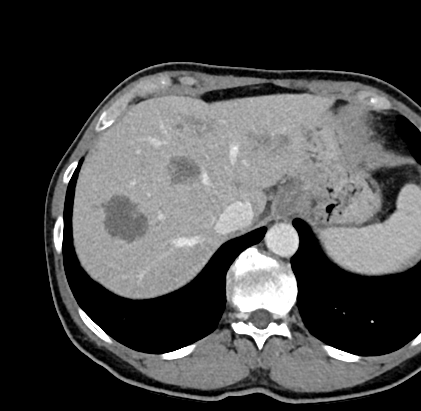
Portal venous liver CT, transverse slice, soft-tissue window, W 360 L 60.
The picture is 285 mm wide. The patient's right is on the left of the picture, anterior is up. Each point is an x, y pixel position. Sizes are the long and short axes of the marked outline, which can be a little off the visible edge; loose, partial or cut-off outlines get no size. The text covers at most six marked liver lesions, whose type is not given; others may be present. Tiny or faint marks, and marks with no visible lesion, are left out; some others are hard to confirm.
- Findings: Four marked liver lesions are seen on this slice. (1) Hypoattenuating lesion, 34 x 27 mm, in the right lobe, at (122, 219). (2) Poorly enhancing, hypoattenuating lesion, in the liver, at (182, 169). This slice passes near its lower end. (3) Hypoattenuating lesion in the left lobe, at (277, 146). (4) Hypoattenuating lesion, in the liver, at (198, 125).
- Appearance: Lesion 1 is hypoattenuating to the liver parenchyma by about 70 HU (40 versus 110 HU). It is well circumscribed.
- Impression: Four liver lesions in both lobes on this slice. All are hypoattenuating to the liver.